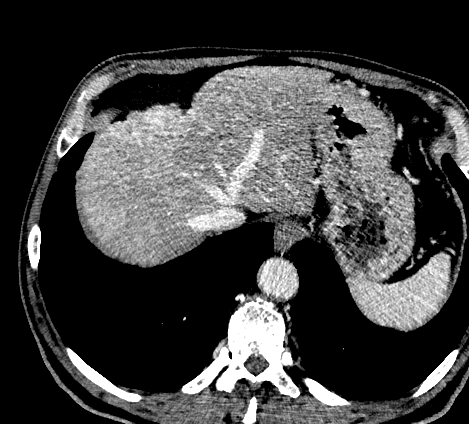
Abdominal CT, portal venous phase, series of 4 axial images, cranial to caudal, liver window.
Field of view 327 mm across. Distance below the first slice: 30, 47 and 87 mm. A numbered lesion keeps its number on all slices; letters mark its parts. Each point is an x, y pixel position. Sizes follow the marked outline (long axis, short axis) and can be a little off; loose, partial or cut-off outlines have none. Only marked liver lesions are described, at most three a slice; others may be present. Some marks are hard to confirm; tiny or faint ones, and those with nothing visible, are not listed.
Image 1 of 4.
This slice shows two marked areas that join into one lesion outside it. (1a) Faintly hypoattenuating part in the liver, at (194, 154). (1b) Part in the liver, at (146, 129). Part 1a's attenuation is about 80 HU; the adjacent liver is about 95 HU.
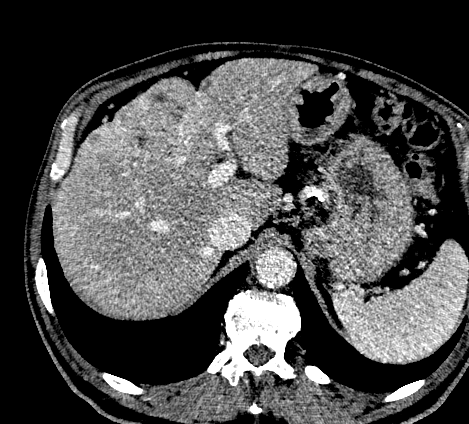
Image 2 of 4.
Three focal liver lesions are marked on this slice. (1) Lobulated mass lesion with heterogeneous enhancement in the liver, subcapsular, at (153, 128). (2) Hypoattenuating lesion in the right hepatic lobe, at (103, 160). It is larger on the slices below. (3) Hypoattenuating focal lesion, in the right hepatic lobe, at (95, 138). Lesion 1's outline is notched, as when neighboring lesions touch.
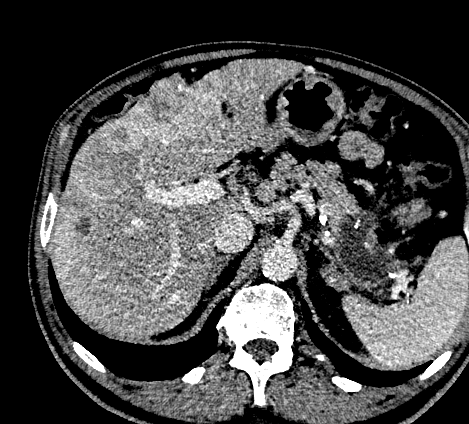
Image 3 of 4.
This slice shows four marked areas, which belong to three liver lesions. (1) Faintly hypoattenuating lesion, in the liver, at (169, 96). (2a) Slightly hypoattenuating part in the right hepatic lobe, at (106, 157). (4) 13 by 11 mm rounded hypoattenuating focal lesion in the right liver lobe, at (83, 225). Lesion 1's attenuation is about 85 HU; the adjacent liver is about 100 HU.
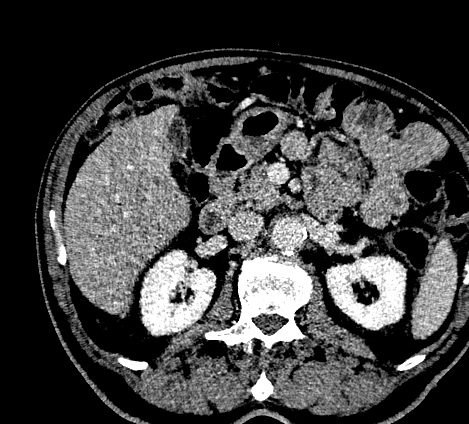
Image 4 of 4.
No marked lesion here.
Summary: These slices show four marked liver lesions.